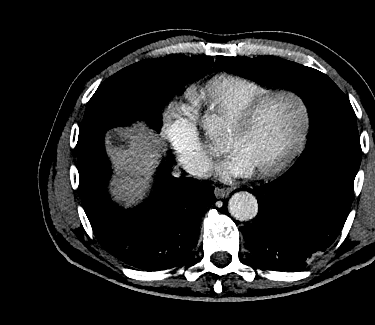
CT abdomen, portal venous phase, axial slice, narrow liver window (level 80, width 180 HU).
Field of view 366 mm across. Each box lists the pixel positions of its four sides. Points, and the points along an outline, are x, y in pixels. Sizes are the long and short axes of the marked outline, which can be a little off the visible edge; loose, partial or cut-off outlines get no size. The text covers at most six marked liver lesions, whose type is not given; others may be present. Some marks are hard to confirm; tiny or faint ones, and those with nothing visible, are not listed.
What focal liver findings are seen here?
A lesion is seen mostly in the right hepatic lobe. It is larger on the slices below.
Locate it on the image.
Location on the image: (134, 134).